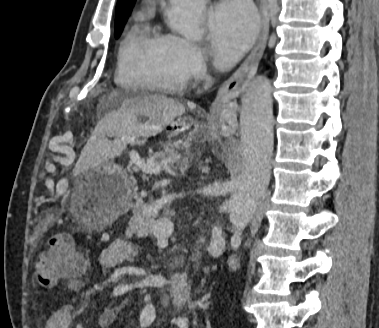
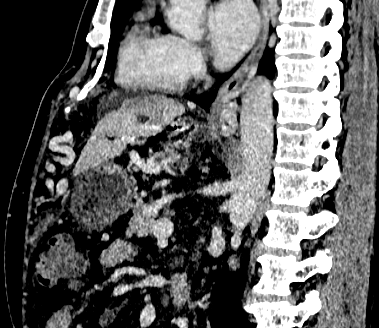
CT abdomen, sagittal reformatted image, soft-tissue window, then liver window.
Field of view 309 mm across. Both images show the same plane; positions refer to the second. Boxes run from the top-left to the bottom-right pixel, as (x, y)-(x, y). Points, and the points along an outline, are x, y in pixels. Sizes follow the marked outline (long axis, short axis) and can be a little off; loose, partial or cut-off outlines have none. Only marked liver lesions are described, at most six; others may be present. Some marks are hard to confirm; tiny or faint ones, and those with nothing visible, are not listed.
FINDINGS: This plane shows two marked areas that join into one lesion outside it. (1a) Faintly hypoattenuating part, in the liver, at (145, 103). (1b) 1.0 x 0.8 cm hypoattenuating part in the liver, within (137, 114)-(148, 123). Part 1a is hypoattenuating to the liver parenchyma by about 15 HU (60 versus 75 HU).